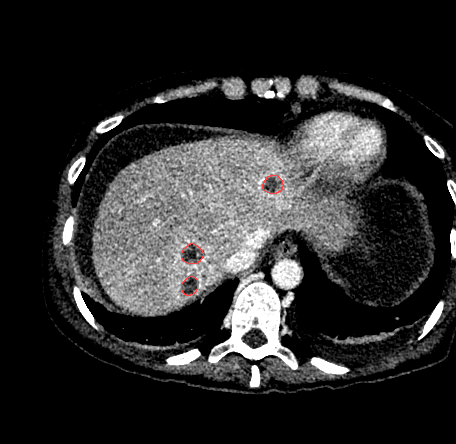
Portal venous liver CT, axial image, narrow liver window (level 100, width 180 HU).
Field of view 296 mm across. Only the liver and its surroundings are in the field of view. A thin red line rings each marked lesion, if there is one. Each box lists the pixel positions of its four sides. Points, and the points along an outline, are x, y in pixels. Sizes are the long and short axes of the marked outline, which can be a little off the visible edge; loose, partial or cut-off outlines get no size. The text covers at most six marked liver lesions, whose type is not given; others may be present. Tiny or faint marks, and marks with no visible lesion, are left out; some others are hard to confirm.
FINDINGS: Three focal liver lesions are marked on this slice. (1) 14 x 12 mm rounded hypoattenuating, poorly enhancing lesion in the liver, at (192, 254). (2) 13 x 11 mm rounded hypoattenuating lesion in the left lobe, at (273, 184). (3) Poorly enhancing, hypoattenuating lesion, 12 x 10 mm, in the liver, at (189, 286). Lesion 1 is hypoattenuating to the liver parenchyma by about 75 HU (50 versus 125 HU).
IMPRESSION: Three liver lesions, the largest 1.4 cm on this slice. All are hypoattenuating to the liver.